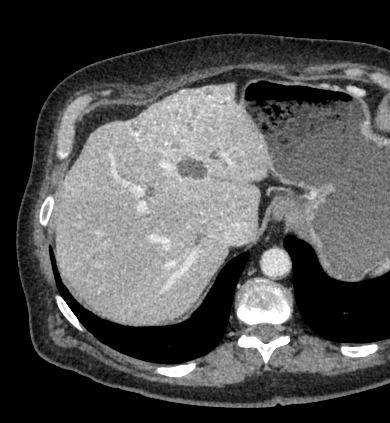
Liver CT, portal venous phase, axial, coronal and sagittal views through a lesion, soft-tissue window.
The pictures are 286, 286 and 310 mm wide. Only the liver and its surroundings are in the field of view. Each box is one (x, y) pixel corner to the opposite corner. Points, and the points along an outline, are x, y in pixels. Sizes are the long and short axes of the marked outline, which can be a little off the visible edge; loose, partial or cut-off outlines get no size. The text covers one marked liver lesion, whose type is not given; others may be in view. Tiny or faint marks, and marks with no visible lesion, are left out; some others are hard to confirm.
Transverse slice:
This slice shows an oval hypoattenuating lesion in the liver, about 22 by 14 mm. Its attenuation is about 30 HU; the adjacent liver is about 125 HU. It is well circumscribed. Its outline runs through 185,158 191,158 200,162 206,170 204,176 201,178 182,176 178,171 178,163.
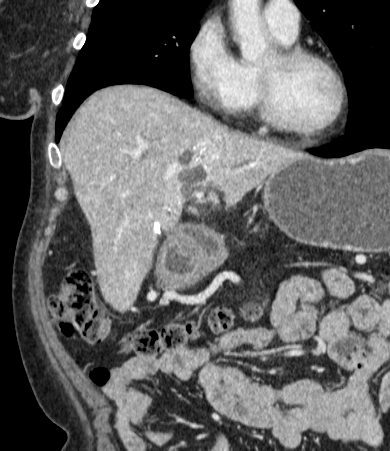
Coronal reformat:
It lies at (189, 177).
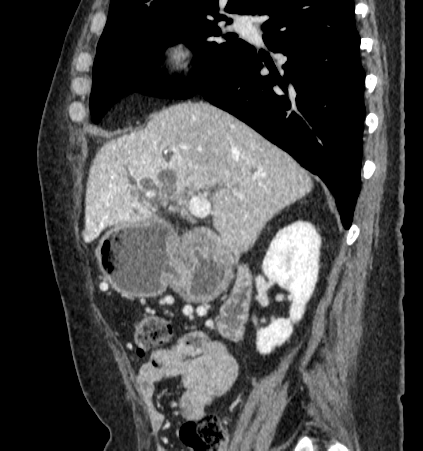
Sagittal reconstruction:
20 by 15 mm. Its edge follows 168,167 175,169 177,176 174,183 174,190 171,193 165,192 162,184 158,179 158,173 162,169.
Impression: Oval hypoattenuating lesion in the liver.